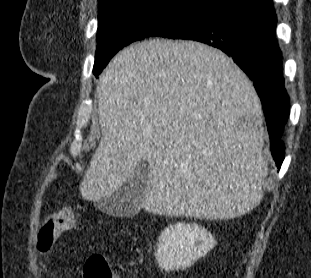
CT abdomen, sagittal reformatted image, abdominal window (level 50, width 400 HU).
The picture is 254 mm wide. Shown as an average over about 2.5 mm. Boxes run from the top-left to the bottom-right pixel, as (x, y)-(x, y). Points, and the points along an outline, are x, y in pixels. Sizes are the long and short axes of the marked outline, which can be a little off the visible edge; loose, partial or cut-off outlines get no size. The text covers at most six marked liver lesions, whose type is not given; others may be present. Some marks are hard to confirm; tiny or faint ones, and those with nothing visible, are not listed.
On this image: This plane shows a hypoattenuating lesion in the right liver lobe, toward the back, about 22 by 18 mm. It is hypoattenuating to the liver parenchyma by about 30 HU (60 versus 90 HU). Outline: (247, 111) (260, 115) (261, 121) (259, 130) (243, 131) (238, 129) (236, 126) (235, 124) (236, 117) (238, 115) (246, 113).
Summary: Hypoattenuating lesion in the right liver lobe, up to 2.2 cm here.